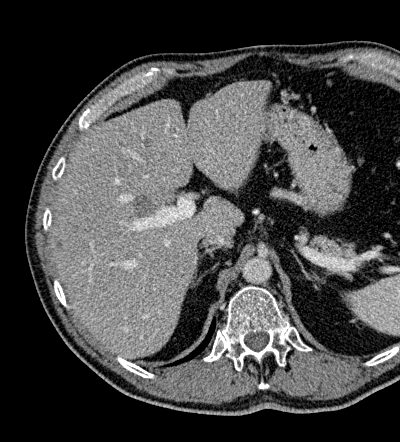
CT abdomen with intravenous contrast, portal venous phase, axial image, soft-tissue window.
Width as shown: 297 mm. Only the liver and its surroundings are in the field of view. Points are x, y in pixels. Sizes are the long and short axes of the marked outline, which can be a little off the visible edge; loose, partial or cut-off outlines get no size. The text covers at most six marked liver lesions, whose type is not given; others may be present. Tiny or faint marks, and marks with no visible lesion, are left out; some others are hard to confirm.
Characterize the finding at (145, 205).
Round hypoattenuating, poorly enhancing lesion in the right lobe. This slice passes near its lower end. It is hypoattenuating to the liver parenchyma by about 50 HU (50 versus 100 HU).
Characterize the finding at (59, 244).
Hypoattenuating lesion in the right liver lobe, about 3 mm. It is too small to characterize.